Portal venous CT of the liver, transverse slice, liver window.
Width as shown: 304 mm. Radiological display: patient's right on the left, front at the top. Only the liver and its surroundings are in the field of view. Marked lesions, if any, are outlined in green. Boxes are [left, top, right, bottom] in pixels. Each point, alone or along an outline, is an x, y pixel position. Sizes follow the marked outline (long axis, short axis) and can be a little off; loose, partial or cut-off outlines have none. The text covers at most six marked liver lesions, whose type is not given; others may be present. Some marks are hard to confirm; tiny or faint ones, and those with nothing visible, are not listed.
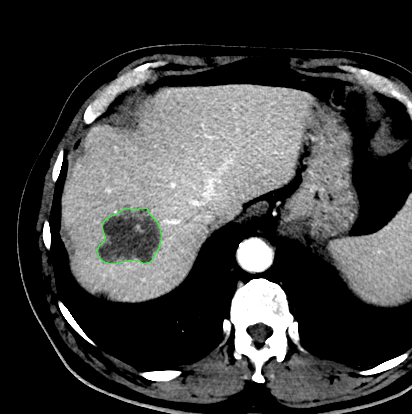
A hypoattenuating, poorly enhancing mass is seen in the right liver lobe; it measures about 5.0 x 4.5 cm on this slice. It is hypoattenuating to the liver parenchyma by about 60 HU (35 versus 95 HU).